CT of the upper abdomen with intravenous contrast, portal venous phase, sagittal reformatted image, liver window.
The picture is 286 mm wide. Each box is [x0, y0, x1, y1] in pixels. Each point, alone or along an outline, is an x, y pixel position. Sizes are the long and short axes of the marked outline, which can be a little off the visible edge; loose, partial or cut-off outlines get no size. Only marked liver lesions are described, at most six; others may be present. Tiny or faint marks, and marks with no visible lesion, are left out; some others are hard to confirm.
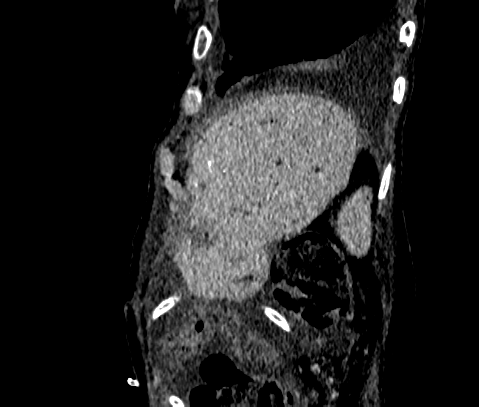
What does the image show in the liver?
This plane shows at least two marked liver lesions. (1) Rounded hypoattenuating lesion, 16 x 16 mm, in the right lobe, outline 198,224 208,226 211,231 212,240 210,245 207,245 206,247 193,247 189,240 188,229 192,226 197,226. (2) Hypoattenuating lesion, in the right hepatic lobe, at (201, 186). This plane passes near its edge.
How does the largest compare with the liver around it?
Lesion 1 measures about 65 HU against about 100 HU in the liver around it.